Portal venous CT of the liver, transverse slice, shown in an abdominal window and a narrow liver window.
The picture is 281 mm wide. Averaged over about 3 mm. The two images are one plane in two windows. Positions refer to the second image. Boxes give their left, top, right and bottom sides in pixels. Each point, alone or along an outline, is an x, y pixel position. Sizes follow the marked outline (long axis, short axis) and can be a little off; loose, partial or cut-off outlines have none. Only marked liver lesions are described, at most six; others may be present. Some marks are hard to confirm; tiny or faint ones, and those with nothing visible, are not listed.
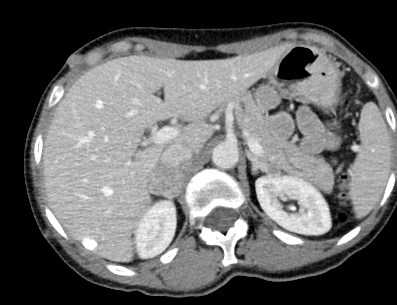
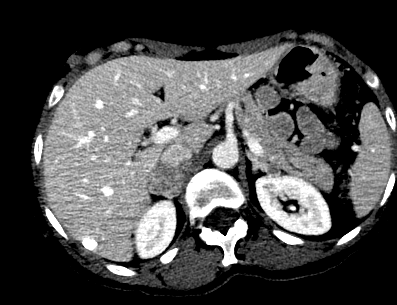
Findings: This slice shows an ovoid markedly hyperattenuating lesion in the right hepatic lobe, toward the back, about 11 x 8 mm. A markedly hyperattenuating focus of over 1000 HU lies within it at (89, 244). Location on the image: left=82, top=239, right=97, bottom=249.
Impression: Ovoid markedly hyperattenuating lesion in the right hepatic lobe, up to 1.1 cm here.